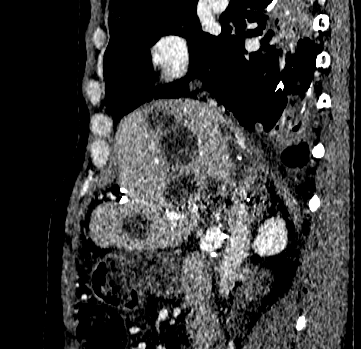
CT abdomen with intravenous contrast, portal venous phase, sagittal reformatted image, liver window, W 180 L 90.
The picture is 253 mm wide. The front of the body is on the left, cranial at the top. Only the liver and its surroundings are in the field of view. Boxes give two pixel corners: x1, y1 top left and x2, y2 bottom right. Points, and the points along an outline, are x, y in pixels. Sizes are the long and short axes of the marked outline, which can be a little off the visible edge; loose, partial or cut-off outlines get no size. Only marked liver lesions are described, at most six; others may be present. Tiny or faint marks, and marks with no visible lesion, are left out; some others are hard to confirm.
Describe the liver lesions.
Four focal liver lesions are marked on this plane. (1) Hypoattenuating lesion, 78 by 34 mm overall, in the liver, outline 155,106 166,108 178,124 196,135 197,154 185,168 186,172 193,174 199,184 209,175 219,178 223,183 221,193 206,196 199,192 177,206 168,202 164,194 168,167 159,142 161,134 149,129 145,119 150,108. (2) Hypoattenuating, poorly enhancing focal lesion, 20 by 18 mm, in the liver, within x1=122 y1=214 x2=149 y2=239. (3) Poorly enhancing, hypoattenuating lesion in the liver, at (226, 130). This plane passes near its edge. (4) Hypoattenuating lesion in the liver, at (239, 173).
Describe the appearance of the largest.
Lesion 1 measures about 40 HU against about 95 HU in the liver around it. It enhances only in part, measuring from about 10 to 75 HU. Its outline is notched, as when neighboring lesions touch.